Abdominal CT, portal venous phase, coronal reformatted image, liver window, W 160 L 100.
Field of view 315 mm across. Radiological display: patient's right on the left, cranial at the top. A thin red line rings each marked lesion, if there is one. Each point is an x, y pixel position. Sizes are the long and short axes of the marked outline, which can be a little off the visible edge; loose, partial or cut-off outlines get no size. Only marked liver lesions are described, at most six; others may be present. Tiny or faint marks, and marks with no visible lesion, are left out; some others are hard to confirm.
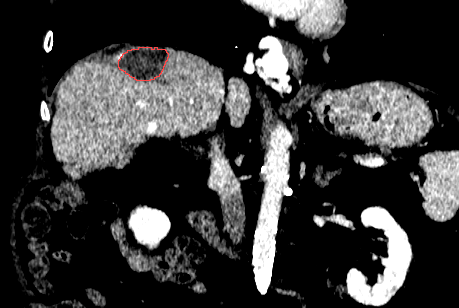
On this image: This plane shows an ovoid hypoattenuating, poorly enhancing mass lesion in the right lobe, subcapsular, about 3.4 x 2.2 cm. It is hypoattenuating to the liver parenchyma by about 60 HU (55 versus 115 HU).
Impression: Ovoid hypoattenuating, poorly enhancing mass lesion, 3.4 cm, in the right lobe.